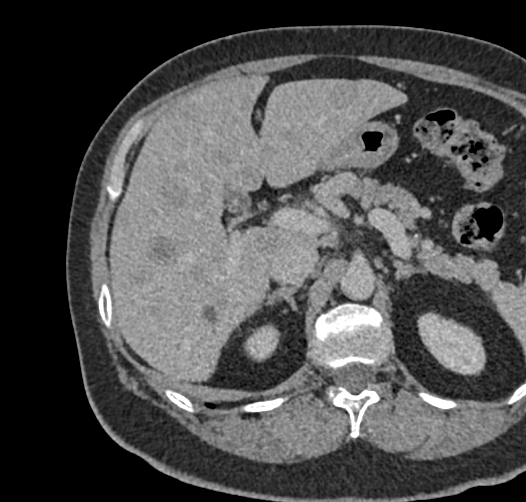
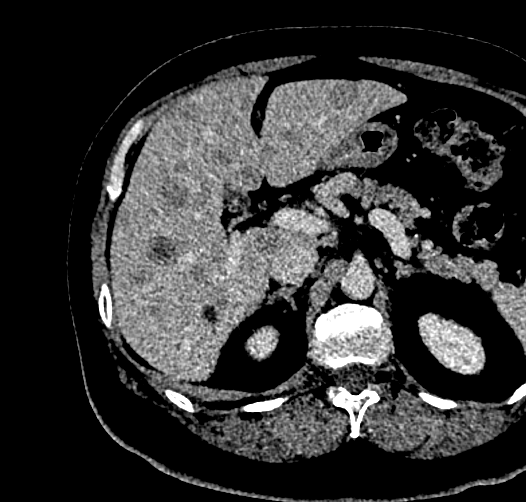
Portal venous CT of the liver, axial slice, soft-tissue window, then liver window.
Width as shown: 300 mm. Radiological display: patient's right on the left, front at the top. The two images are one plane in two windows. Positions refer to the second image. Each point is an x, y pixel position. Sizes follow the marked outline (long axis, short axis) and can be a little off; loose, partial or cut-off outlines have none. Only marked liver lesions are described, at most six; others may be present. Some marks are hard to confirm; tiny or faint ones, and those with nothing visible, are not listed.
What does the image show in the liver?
There are at least eight marked areas on this slice; they are parts of at least seven liver lesions. (1a) Rounded hypoattenuating part, 2.1 x 1.8 cm, in the right lobe, at (173, 196). (2) Rounded poorly enhancing, hypoattenuating lesion, 2.1 x 1.8 cm, in the right lobe, at (162, 251). (3) Slightly hypoattenuating lesion, in the left hepatic lobe, subcapsular, at (344, 96). This slice passes near its lower end. (1b) Hypoattenuating part in the right hepatic lobe, at (201, 273). (4) 1.2 x 1.1 cm round hypoattenuating lesion in the liver, at (266, 241). (5) Hypoattenuating focal lesion, 1.3 x 1.0 cm, in the right lobe, at (140, 275).
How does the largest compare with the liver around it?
Part 1a is hypoattenuating to the liver parenchyma by about 20 HU (60 versus 80 HU).